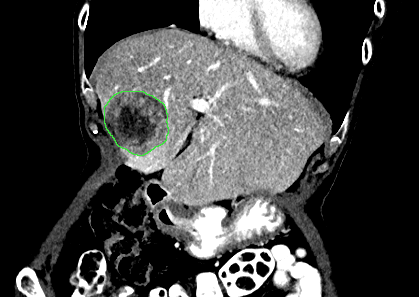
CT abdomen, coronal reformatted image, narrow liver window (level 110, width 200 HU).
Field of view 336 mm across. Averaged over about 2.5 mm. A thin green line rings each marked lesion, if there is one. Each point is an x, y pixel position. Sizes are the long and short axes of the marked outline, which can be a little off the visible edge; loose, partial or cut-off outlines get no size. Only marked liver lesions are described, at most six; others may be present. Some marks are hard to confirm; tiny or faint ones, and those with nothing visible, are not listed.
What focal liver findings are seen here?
There is a hypoattenuating mass in the liver, measuring about 55 by 47 mm.
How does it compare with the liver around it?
It measures about 75 HU against about 130 HU in the liver around it. It is heterogeneous, ranging from about 30 to 120 HU.